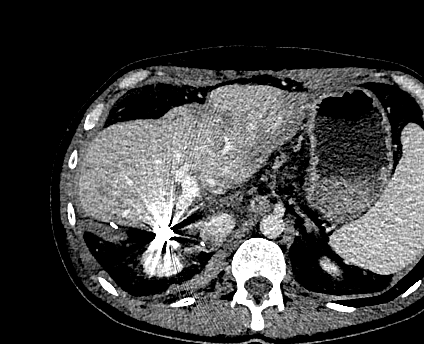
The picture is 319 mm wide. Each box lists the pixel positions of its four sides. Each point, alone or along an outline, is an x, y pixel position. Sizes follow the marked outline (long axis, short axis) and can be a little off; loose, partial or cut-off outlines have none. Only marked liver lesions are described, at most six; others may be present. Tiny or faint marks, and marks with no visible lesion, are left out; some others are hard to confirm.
Liver CT, portal venous phase, transverse slice, liver window, W 180 L 70.
Findings: Hypoattenuating lesion in the right liver lobe. It is larger on the slices above. It measures about 70 HU against about 90 HU in the liver around it. Position: (101, 192).
IMPRESSION: Hypoattenuating lesion in the right liver lobe.